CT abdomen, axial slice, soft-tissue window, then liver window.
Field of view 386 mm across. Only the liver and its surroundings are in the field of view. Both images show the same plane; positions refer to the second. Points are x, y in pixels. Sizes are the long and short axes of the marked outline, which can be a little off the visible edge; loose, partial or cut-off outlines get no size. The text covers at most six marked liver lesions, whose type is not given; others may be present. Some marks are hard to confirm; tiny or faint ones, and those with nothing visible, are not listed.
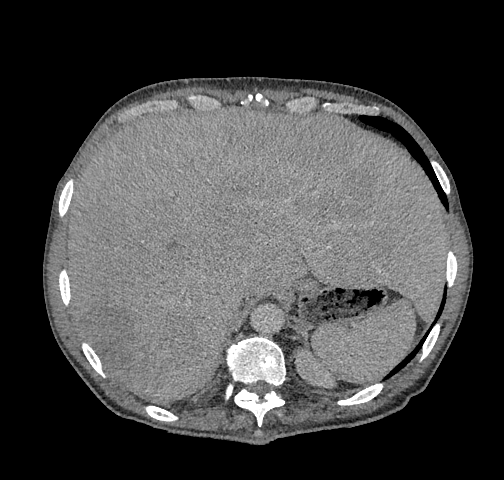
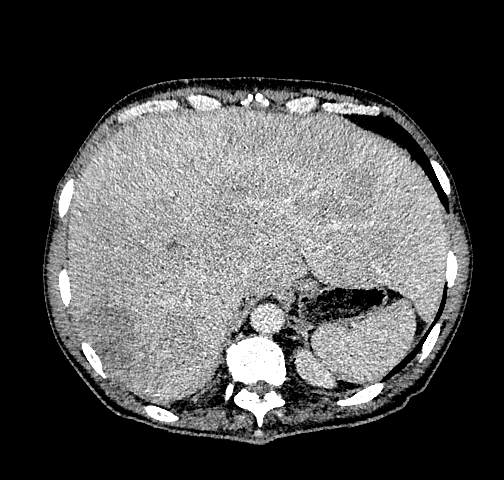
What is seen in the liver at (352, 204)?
Large lobulated faintly hypoattenuating lesion in the left lobe. It is hypoattenuating to the liver parenchyma by about 15 HU (65 versus 80 HU). It may consist of adjoining lesions.
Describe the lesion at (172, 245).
Hypoattenuating lesion in the liver, about 9 x 6 mm.
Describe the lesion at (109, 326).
Ovoid faintly hypoattenuating lesion in the right lobe, posteriorly, about 57 x 39 mm. It is hypoattenuating to the liver parenchyma by about 15 HU (45 versus 60 HU).